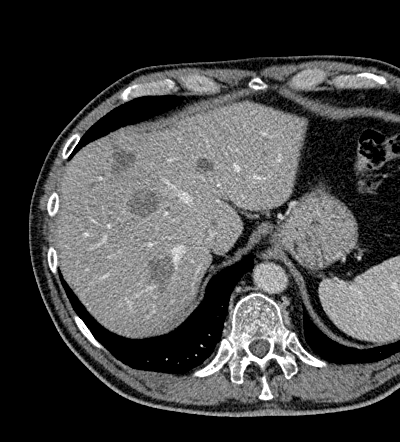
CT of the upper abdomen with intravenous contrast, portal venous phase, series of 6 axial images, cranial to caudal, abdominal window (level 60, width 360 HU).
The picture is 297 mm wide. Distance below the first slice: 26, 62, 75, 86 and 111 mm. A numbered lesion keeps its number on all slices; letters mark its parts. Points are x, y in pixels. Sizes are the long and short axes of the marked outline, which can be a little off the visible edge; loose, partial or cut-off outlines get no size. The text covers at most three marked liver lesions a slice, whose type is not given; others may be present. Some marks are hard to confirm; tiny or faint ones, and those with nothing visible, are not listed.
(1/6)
This slice shows at least four marked liver lesions. (1) 24 by 20 mm round poorly enhancing, hypoattenuating lesion in the right lobe, at (142, 203). (2) 24 by 21 mm rounded hypoattenuating, poorly enhancing lesion in the right liver lobe, at (160, 270). (3) 23 by 20 mm hypoattenuating, poorly enhancing lesion in the right hepatic lobe, anteriorly, at (121, 160). Lesion 1 is hypoattenuating to the liver parenchyma by about 45 HU (45 versus 90 HU).
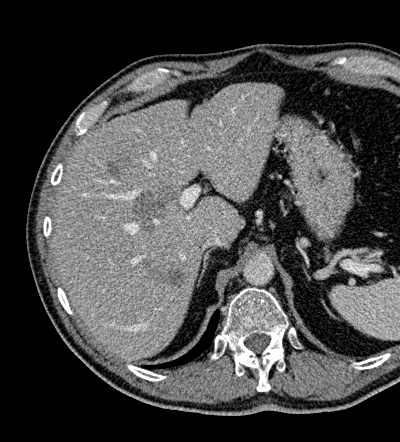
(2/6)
Three marked liver lesions are seen on this slice. (1) Poorly enhancing, hypoattenuating lesion, 38 by 27 mm, mostly in the right hepatic lobe, at (148, 207). (2) Hypoattenuating, poorly enhancing lesion, in the right liver lobe, at (171, 275). (3) Hypoattenuating lesion in the right liver lobe, at (121, 163). It is larger on the slices above. Lesion 1 is hypoattenuating to the liver parenchyma by about 30 HU (55 versus 85 HU).
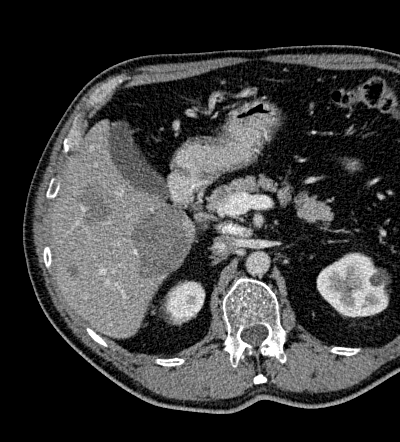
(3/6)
This slice shows three marked liver lesions. (4) 55 by 43 mm hypoattenuating, poorly enhancing lesion mainly in the right lobe, abutting the liver capsule, at (161, 237). (5) 31 by 26 mm rounded poorly enhancing, hypoattenuating mass lesion in the right hepatic lobe, at (97, 202). (6) Hypoattenuating focal lesion, 9 by 7 mm, in the right lobe, at (73, 270). Lesion 4 measures about 50 HU against about 85 HU in the liver around it.
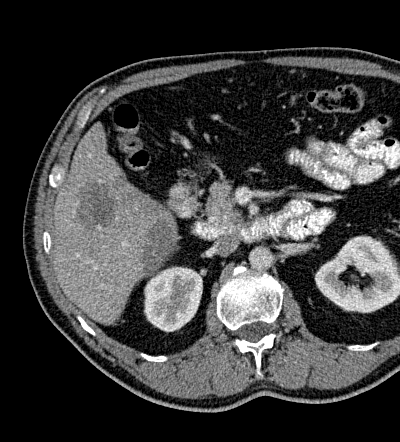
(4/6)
Two focal liver lesions are marked on this slice. (5) 36 by 32 mm hypoattenuating, poorly enhancing lesion in the right lobe, at (97, 205). (4) 41 by 25 mm ovoid hypoattenuating, poorly enhancing mass lesion in the right lobe, subcapsular, at (159, 242). Lesion 5's attenuation is about 45 HU; the adjacent liver is about 80 HU.
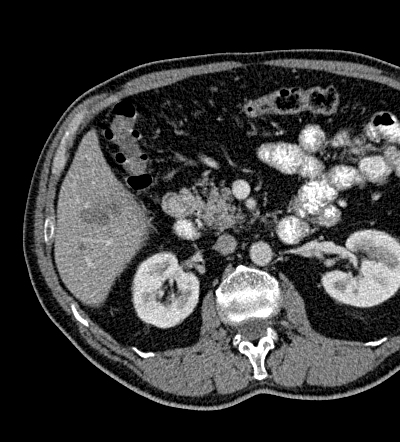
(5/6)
Two marked liver lesions are seen on this slice. (5) Oval hypoattenuating, poorly enhancing mass lesion, 33 by 21 mm, in the right hepatic lobe, at (100, 210). (7) 5 mm hypoattenuating lesion in the right lobe, at (81, 247). Lesion 7 is too small to characterize. Lesion 5's attenuation is about 50 HU; the adjacent liver is about 85 HU.
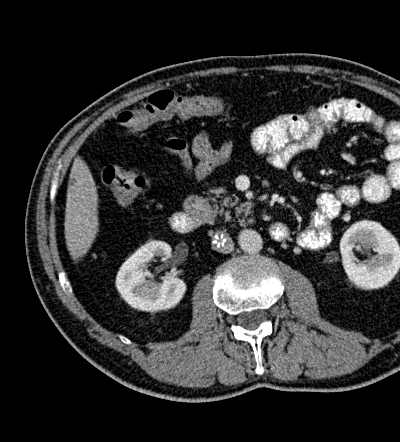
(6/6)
(8) A hypoattenuating focal lesion is seen in the right lobe; it measures about 5 mm on this slice. It is too small to characterize. It lies at (72, 180).
IMPRESSION: More than 15 liver lesions are marked in the scan. The largest spans 63 mm transverse, 54 mm anteroposterior and 48 mm craniocaudal, volume about 54 mL.